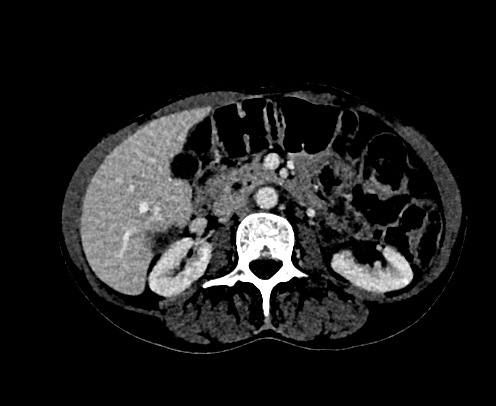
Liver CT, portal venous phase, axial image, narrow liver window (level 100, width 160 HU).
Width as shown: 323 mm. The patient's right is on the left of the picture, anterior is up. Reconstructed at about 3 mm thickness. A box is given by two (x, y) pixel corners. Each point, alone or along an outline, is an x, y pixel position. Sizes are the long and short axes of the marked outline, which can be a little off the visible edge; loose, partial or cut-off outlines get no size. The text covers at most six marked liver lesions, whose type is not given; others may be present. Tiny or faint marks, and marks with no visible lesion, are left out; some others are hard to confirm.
There is a poorly enhancing, hypoattenuating focal lesion in the right hepatic lobe, measuring about 2.2 x 1.5 cm. It is hypoattenuating to the liver parenchyma by about 70 HU (45 versus 115 HU). Its outline runs through (171, 225) (178, 228) (177, 238) (173, 242) (165, 244) (163, 250) (153, 250) (148, 241) (148, 233).